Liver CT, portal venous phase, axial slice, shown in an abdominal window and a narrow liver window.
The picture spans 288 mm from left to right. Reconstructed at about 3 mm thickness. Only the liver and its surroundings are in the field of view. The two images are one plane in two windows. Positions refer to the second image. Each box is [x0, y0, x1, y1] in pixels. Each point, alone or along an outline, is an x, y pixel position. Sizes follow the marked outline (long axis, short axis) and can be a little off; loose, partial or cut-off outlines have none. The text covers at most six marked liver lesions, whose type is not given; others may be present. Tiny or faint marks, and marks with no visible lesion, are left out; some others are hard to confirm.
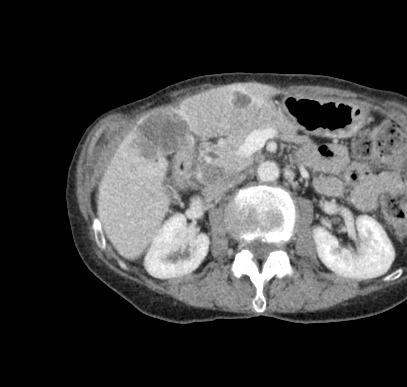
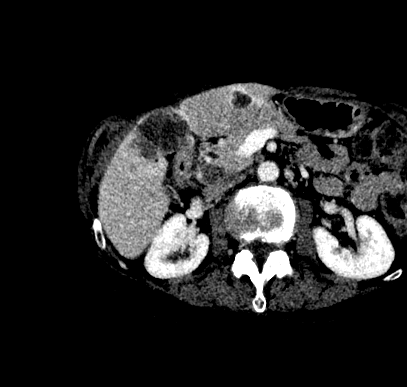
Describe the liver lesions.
Two focal liver lesions are marked on this slice. (1) 4.3 x 3.2 cm hypoattenuating lesion mainly in the right lobe, outline 159,111 174,112 186,122 189,129 189,142 187,147 180,152 169,153 154,160 145,158 130,144 139,124 143,119 149,114. (2) 1.3 x 1.2 cm round poorly enhancing, hypoattenuating focal lesion in the left hepatic lobe, outline 237,91 240,91 249,97 250,102 246,106 237,107 234,105 233,97 234,93.
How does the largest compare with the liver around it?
Lesion 1 is hypoattenuating to the liver parenchyma by about 75 HU (55 versus 130 HU). It enhances only in part, measuring from about 30 to 95 HU.